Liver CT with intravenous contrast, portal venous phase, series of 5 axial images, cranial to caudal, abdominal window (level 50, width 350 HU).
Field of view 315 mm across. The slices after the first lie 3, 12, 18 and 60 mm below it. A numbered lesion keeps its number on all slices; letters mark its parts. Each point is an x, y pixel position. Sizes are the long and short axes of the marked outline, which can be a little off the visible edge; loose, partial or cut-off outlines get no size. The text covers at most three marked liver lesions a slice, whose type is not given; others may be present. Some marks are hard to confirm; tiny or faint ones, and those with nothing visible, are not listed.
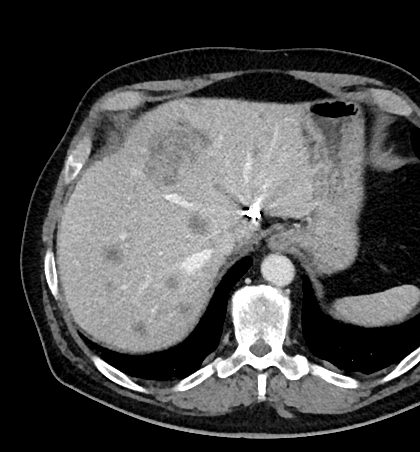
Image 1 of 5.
This slice shows seven marked liver lesions. (1) Hypoattenuating lesion in the liver, at (171, 145). (2) Round hypoattenuating lesion, 18 by 15 mm, in the right lobe, at (113, 255). (3) 17 by 15 mm round hypoattenuating lesion in the liver, at (197, 224). Lesion 1 is hypoattenuating to the liver parenchyma by about 30 HU (75 versus 105 HU).
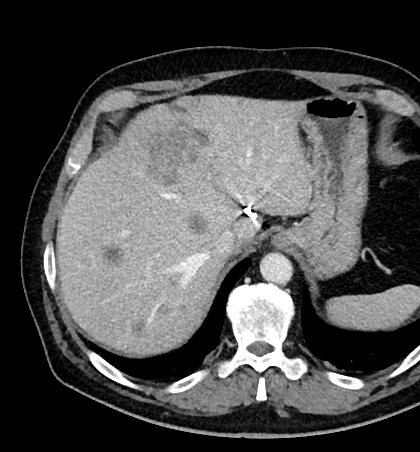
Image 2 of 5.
At least five marked liver lesions are seen on this slice. (1) Hypoattenuating lesion, in the liver, at (170, 145). (2) Hypoattenuating, poorly enhancing focal lesion, 19 by 17 mm, in the right hepatic lobe, at (112, 255). (3) Rounded hypoattenuating lesion, 17 by 14 mm, in the liver, at (198, 224). Lesion 1 measures about 75 HU against about 105 HU in the liver around it.
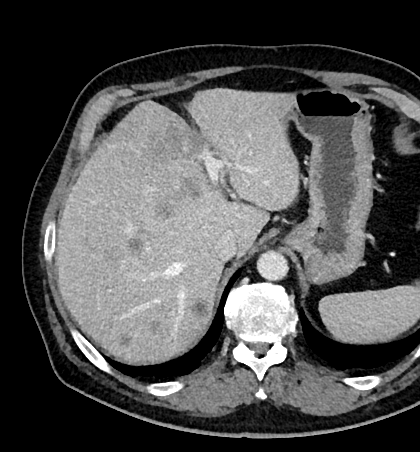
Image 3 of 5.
Six focal liver lesions are marked on this slice. (1) Large hypoattenuating mass in the liver, at (170, 142). (4) 15 by 14 mm rounded hypoattenuating, poorly enhancing focal lesion in the right lobe, toward the back, at (200, 308). (5) 12 by 11 mm rounded hypoattenuating, poorly enhancing lesion in the right hepatic lobe, at (135, 244). Lesion 1 is hypoattenuating to the liver parenchyma by about 20 HU (90 versus 110 HU). It could be a cluster of lesions or two adjacent lesions that have merged.
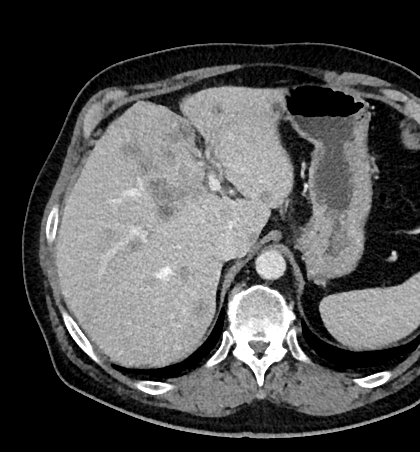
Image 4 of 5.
At least eight marked liver lesions are seen on this slice. (1) Large hypoattenuating lesion, in the liver, at (171, 187). (4) 11 by 10 mm round hypoattenuating lesion in the right liver lobe, toward the back, at (200, 309). (5) Hypoattenuating focal lesion, 11 by 9 mm, in the right liver lobe, at (134, 245). Lesion 1's attenuation is about 85 HU; the adjacent liver is about 110 HU. It enhances unevenly, from about 50 to 110 HU.
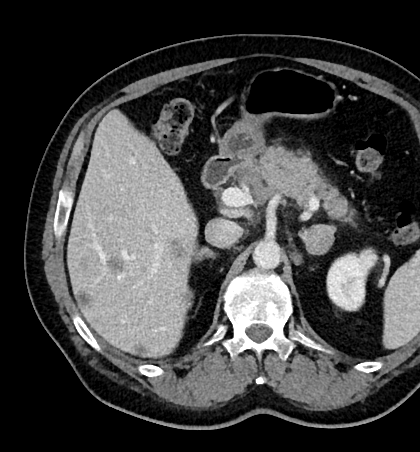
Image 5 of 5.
This slice shows at least five marked liver lesions. (6) Oval hypoattenuating focal lesion, 16 by 12 mm, in the right liver lobe, at (176, 249). (7) 14 by 12 mm hypoattenuating lesion in the right hepatic lobe, at (116, 264). (8) 13 by 11 mm rounded poorly enhancing, hypoattenuating focal lesion in the right lobe, posteriorly, at (84, 299). Lesion 6 measures about 80 HU against about 120 HU in the liver around it.
IMPRESSION: More than 15 liver lesions are marked in the scan in both lobes.